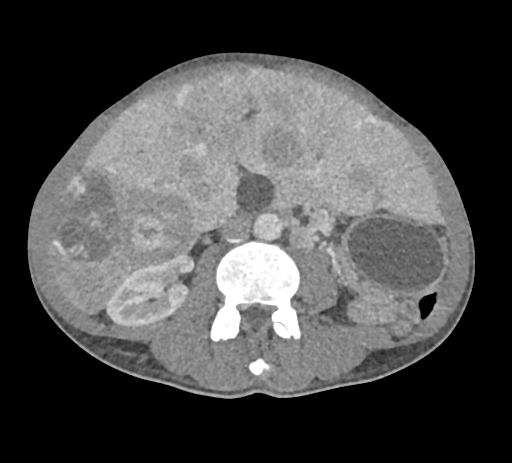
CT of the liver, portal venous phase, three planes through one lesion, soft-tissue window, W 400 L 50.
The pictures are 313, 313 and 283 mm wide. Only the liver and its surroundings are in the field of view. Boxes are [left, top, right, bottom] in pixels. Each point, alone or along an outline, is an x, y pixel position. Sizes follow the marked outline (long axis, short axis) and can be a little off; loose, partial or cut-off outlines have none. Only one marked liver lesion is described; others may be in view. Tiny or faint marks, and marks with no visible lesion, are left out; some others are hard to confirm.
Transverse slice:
This slice shows a hypoattenuating lesion in the right liver lobe, about 91 x 56 mm. It measures about 70 HU against about 105 HU in the liver around it. It enhances only in part, measuring from about 35 to 120 HU. Its edge follows 92,171 106,174 120,193 151,191 173,194 183,199 194,221 195,236 190,245 168,260 146,266 132,264 120,246 101,259 92,261 73,261 56,249 48,234 50,208 62,189 88,178 88,173.
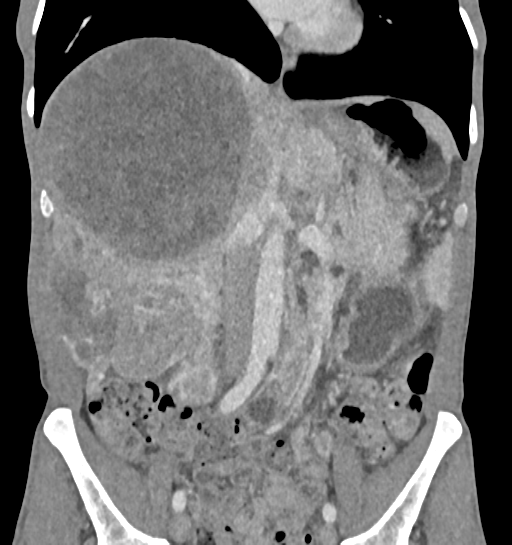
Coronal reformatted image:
95 x 59 mm. Its outline runs through 58,267 79,268 113,288 134,285 179,288 194,309 193,341 179,356 145,377 124,374 111,359 101,365 82,361 80,353 67,346 57,316 48,315 54,299 47,298 47,291 54,290 54,283 65,282.
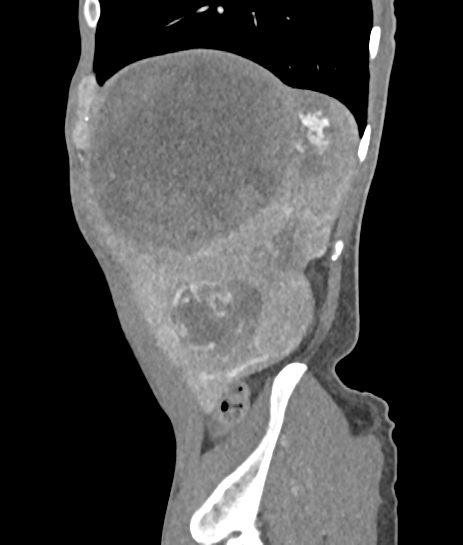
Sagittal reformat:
Location on the image: (219, 318).
Summary: Hypoattenuating lesion in the right liver lobe.